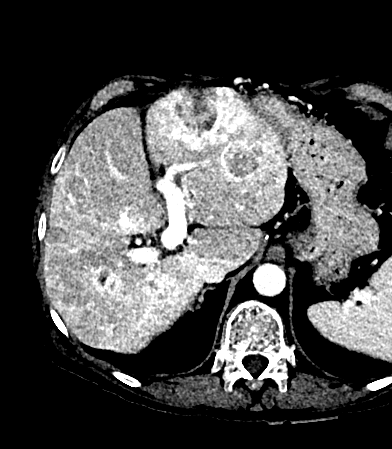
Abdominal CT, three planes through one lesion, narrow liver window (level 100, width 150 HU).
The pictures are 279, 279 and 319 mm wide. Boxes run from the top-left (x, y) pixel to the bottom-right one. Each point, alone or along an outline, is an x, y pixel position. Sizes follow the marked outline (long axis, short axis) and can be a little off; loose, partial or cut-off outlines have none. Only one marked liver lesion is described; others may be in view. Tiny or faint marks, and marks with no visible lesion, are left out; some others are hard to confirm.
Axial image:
A hypoattenuating lesion is seen in the left hepatic lobe; it measures about 26 by 20 mm on this slice. It measures about 120 HU against about 145 HU in the liver around it. Its bounding box is (226, 147) to (261, 176).
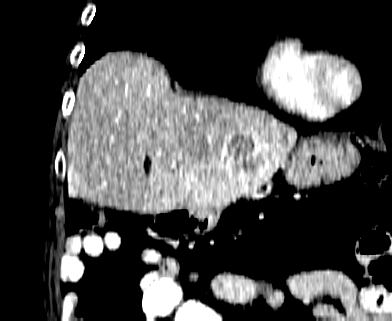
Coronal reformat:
31 by 22 mm. Its bounding box is (227, 135) to (262, 172).
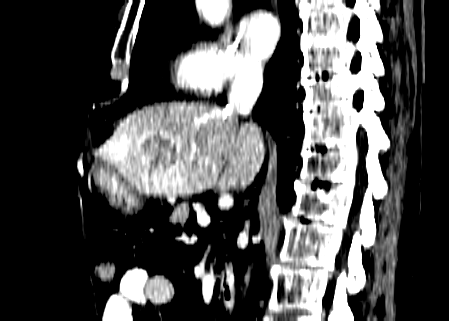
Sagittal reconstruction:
29 by 25 mm. Position: (143, 135) to (175, 172).
Summary: The lesion is 2.7 x 2.4 x 2.7 cm in extent (transverse x anteroposterior x craniocaudal), about 8.1 mL.